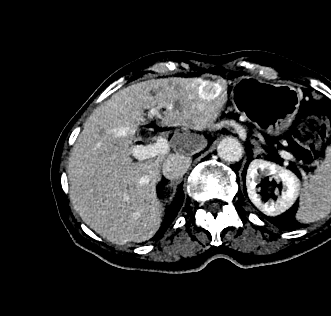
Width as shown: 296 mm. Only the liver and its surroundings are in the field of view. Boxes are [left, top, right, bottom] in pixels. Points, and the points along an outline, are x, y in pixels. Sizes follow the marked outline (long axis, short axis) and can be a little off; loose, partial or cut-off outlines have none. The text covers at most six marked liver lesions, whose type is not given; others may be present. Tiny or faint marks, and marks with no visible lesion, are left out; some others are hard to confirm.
Portal venous liver CT, axial image, liver window, W 160 L 90.
{"findings": "Five focal liver lesions are marked on this slice. (1) 33 x 20 mm hypoattenuating lesion in the liver, within [169, 133, 205, 154]. (2) Slightly hyperattenuating lesion in the left hepatic lobe, at (207, 90). (3) Hypoattenuating lesion in the left liver lobe, at (209, 78). (4) Hypoattenuating lesion, 8 mm, in the liver, within [173, 101, 180, 109]. (5) Hypoattenuating lesion, 6 mm, in the liver, within [150, 90, 155, 95]. At this size, lesions 4 and 5 are too small to characterize.", "appearance": "Lesion 1's attenuation is about 75 HU; the adjacent liver is about 100 HU.", "impression": "Five liver lesions, the largest 3.3 cm on this slice."}